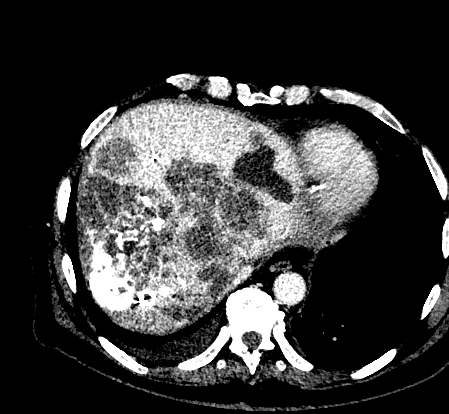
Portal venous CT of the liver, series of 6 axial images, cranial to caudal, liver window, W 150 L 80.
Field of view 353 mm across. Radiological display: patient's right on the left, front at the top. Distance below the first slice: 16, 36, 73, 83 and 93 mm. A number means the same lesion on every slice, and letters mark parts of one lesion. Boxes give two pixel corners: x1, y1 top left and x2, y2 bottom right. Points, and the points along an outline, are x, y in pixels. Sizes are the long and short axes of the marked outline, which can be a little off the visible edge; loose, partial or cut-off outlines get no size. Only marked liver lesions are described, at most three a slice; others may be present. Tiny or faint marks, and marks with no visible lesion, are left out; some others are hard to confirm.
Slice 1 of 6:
(1) This slice shows a heterogeneous lesion in the liver, subcapsular, about 18.9 x 14.2 cm overall. It could be a cluster of lesions or two adjacent lesions that have merged. A markedly hyperattenuating focus of over 500 HU lies within it at (100, 287). Its bounding box is x1=78 y1=131 x2=292 y2=335.
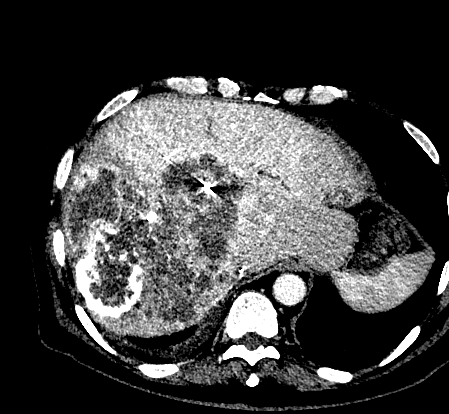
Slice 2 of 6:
Two marked liver lesions are seen on this slice. (1) 15.6 x 14.1 cm heterogeneous mass in the liver, within x1=68 y1=155 x2=243 y2=332. (2) Hypoattenuating lesion, 2.2 x 1.7 cm, in the left lobe, within x1=325 y1=187 x2=351 y2=208. Lesion 1 contains markedly hyperattenuating material (over 500 HU) at (83, 282).
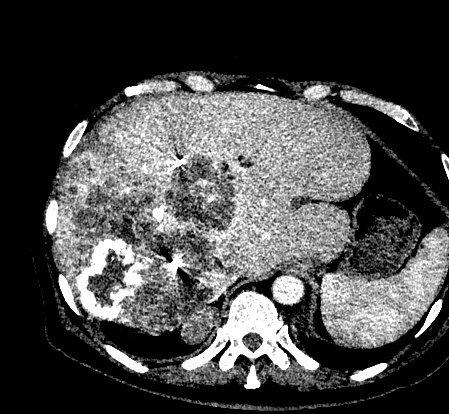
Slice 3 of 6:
(1) Large lobulated heterogeneous mass mainly in the right lobe. Its outline is notched, as when neighboring lesions touch. It contains markedly hyperattenuating material (over 300 HU) at (87, 297). It lies at (142, 263).
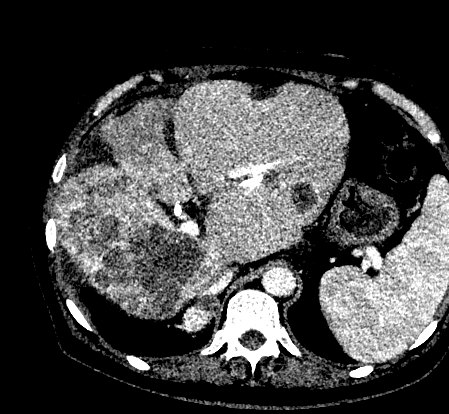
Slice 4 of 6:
This slice shows four marked areas, which belong to three liver lesions. (1a) Large hypoattenuating part, mostly in the right hepatic lobe, at (147, 267). (3) Round hypoattenuating, poorly enhancing lesion, 2.4 x 2.2 cm, in the left lobe, within x1=290 y1=182 x2=316 y2=212. (4) Oval hypoattenuating lesion, 1.9 x 1.2 cm, in the left hepatic lobe, subcapsular, within x1=250 y1=85 x2=274 y2=100. Part 1a's attenuation is about 70 HU; the adjacent liver is about 100 HU. It enhances only in part, measuring from about 35 to 115 HU.
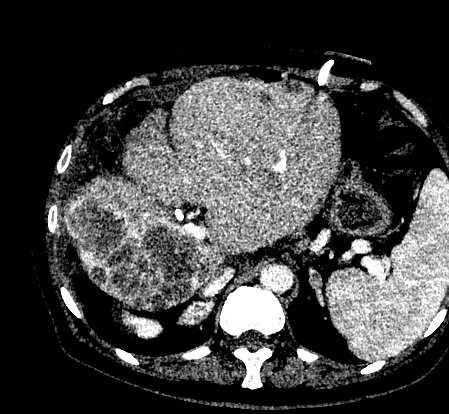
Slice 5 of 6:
This slice shows at least three marked liver lesions. (1) Large slightly hypoattenuating lesion, mostly in the right hepatic lobe, at (125, 237). (5) 1.7 x 1.3 cm hypoattenuating, poorly enhancing lesion in the left hepatic lobe, subcapsular, within x1=282 y1=78 x2=302 y2=94. (4) Hypoattenuating lesion in the left hepatic lobe, at (265, 97). This slice passes near its lower end. Lesion 1 measures about 70 HU against about 85 HU in the liver around it. It enhances only in part, measuring from about 30 to 115 HU.
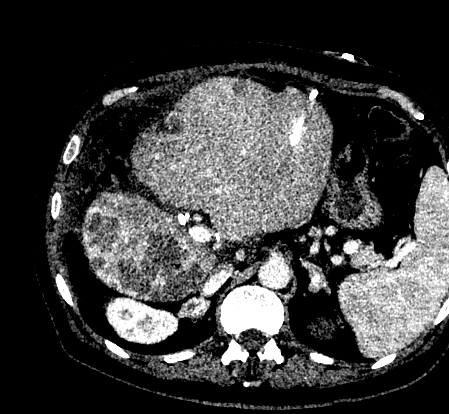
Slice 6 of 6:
Three focal liver lesions are marked on this slice. (1) Large hypoattenuating lesion, mainly in the right lobe, abutting the liver capsule, at (136, 248). (6) 1.8 x 1.4 cm oval hypoattenuating, poorly enhancing lesion in the liver, within x1=161 y1=117 x2=183 y2=134. (7) 1.2 x 1.2 cm rounded hypoattenuating lesion in the left liver lobe, within x1=233 y1=81 x2=247 y2=94. Lesion 1 measures about 75 HU against about 100 HU in the liver around it. It shows heterogeneous contrast enhancement, from about 40 to 120 HU.
Summary: Seven marked liver lesions are seen on these slices in both lobes.